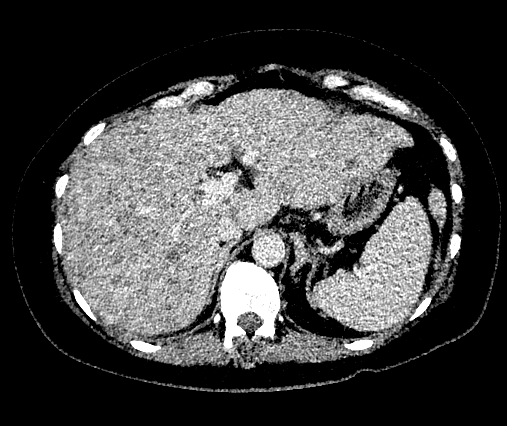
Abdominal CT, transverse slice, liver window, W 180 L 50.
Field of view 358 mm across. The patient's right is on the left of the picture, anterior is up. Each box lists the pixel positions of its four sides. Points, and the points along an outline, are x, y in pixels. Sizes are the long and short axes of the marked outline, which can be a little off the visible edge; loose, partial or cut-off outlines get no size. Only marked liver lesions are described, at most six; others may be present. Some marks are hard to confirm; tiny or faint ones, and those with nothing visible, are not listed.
Three focal liver lesions are marked on this slice. (1) Hypoattenuating lesion in the right lobe, at (173, 255). (2) Hypoattenuating lesion in the left hepatic lobe, at (351, 162). (3) 3 mm hypoattenuating lesion in the right lobe, posteriorly, within left=172, top=280, right=176, bottom=282. Lesion 3 is too small to characterize.